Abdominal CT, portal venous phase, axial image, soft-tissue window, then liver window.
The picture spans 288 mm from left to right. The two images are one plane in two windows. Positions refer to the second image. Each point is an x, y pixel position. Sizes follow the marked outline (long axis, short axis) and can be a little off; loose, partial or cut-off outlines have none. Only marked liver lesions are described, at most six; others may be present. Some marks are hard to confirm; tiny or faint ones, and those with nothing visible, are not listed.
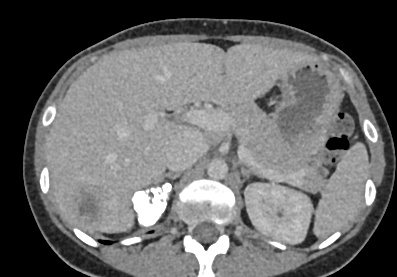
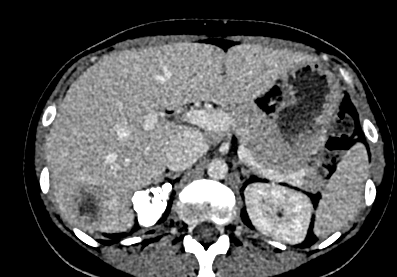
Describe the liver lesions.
Hypoattenuating lesion in the right hepatic lobe, toward the back.
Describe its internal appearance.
It is hypoattenuating to the liver parenchyma by about 30 HU (65 versus 95 HU). It enhances only in part, measuring from about 30 to 90 HU.
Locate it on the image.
It lies at (90, 203).